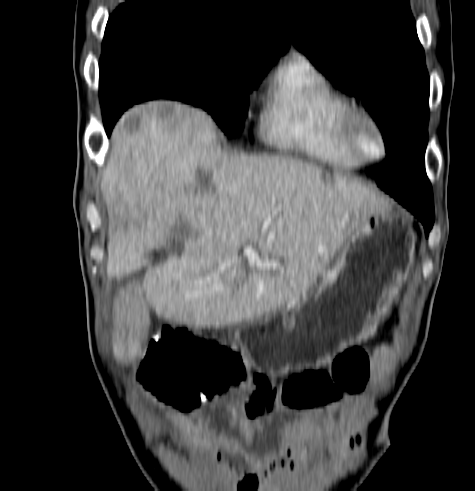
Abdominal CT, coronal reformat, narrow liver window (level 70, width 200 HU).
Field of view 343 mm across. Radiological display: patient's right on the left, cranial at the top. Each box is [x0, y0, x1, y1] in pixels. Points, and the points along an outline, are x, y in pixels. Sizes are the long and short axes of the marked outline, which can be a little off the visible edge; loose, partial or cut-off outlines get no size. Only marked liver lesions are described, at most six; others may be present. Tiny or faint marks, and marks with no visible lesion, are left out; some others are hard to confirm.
- Findings: This plane shows five marked areas, which belong to four liver lesions. (1) Hypoattenuating focal lesion, 29 by 19 mm overall, in the liver, outline 178,218 185,218 186,221 189,221 191,227 194,228 196,238 194,238 193,241 185,242 182,255 171,255 169,249 166,248 166,242 169,238 169,235 171,234 171,228 174,227. (2) Hypoattenuating lesion, mostly in the left hepatic lobe, at (203, 184). (3a) Hypoattenuating part in the liver, subcapsular, at (133, 120). Only its margin lies in this plane. (3b) Round hypoattenuating part in the liver, at (165, 111). Only its margin lies in this plane. (4) Hypoattenuating lesion in the left liver lobe, at (327, 176).
- Appearance: Lesion 1 is hypoattenuating to the liver parenchyma by about 35 HU (55 versus 90 HU). It could be a cluster of lesions or two adjacent lesions that have merged.
- Impression: Multiple liver lesions. All are hypoattenuating to the liver.